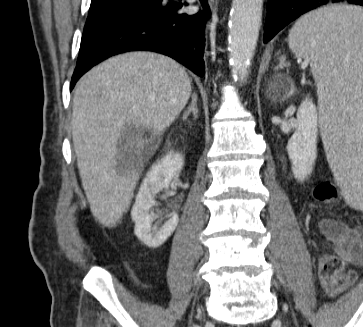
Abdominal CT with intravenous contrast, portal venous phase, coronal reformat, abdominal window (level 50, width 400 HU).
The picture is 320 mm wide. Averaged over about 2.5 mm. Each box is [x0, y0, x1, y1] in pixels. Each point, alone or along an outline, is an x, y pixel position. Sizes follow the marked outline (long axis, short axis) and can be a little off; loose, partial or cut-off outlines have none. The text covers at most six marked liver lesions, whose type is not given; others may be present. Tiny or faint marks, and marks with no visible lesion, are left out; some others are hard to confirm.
Findings: Ovoid hypoattenuating mass lesion in the right lobe, abutting the liver capsule, about 50 by 36 mm. It measures about 35 HU against about 95 HU in the liver around it. It is well circumscribed. Its bounding box is [115, 124, 157, 175].
Summary: Ovoid hypoattenuating mass lesion, 5.0 cm, in the right lobe.